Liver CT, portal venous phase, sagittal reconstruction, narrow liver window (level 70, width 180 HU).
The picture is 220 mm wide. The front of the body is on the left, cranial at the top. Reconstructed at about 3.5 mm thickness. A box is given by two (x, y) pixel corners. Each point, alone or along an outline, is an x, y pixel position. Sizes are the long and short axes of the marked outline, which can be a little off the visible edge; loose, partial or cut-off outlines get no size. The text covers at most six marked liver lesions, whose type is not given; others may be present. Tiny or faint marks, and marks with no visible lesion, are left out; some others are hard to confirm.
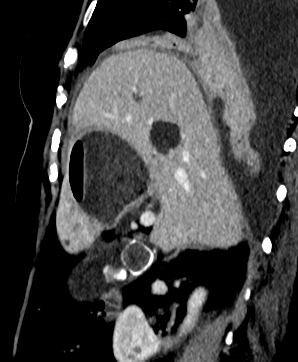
Description: This plane shows three marked liver lesions. (1) 7.0 x 5.8 cm hypoattenuating lesion in the liver, within (69, 131)-(149, 222). (2) Round hypoattenuating lesion, 2.5 x 2.2 cm, in the liver, within (150, 121)-(179, 153). (3) Hypoattenuating focal lesion in the liver, at (155, 205). Lesion 1 measures about 15 HU against about 85 HU in the liver around it. It is heterogeneous. Its margin is well defined.
Impression: Three liver lesions, the largest 7.0 cm on this plane. All are hypoattenuating to the liver.